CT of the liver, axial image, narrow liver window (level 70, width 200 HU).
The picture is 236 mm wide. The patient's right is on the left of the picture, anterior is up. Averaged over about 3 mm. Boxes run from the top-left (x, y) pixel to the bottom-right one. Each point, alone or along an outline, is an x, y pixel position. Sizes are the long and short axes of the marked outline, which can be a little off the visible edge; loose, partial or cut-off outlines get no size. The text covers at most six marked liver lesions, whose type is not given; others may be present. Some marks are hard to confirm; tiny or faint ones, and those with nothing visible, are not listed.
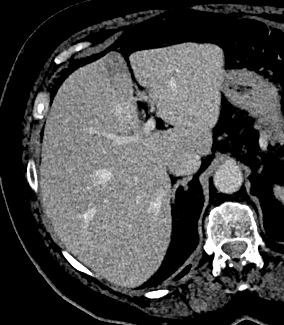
This slice shows a rounded hypoattenuating lesion in the right lobe, toward the front, abutting the liver capsule, about 18 x 17 mm. Its attenuation is about 60 HU; the adjacent liver is about 80 HU. Its outline runs through 111,54 116,54 124,64 124,68 122,71 112,75 107,72 105,67 105,60.